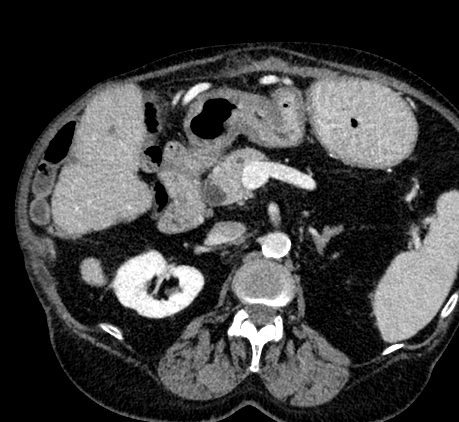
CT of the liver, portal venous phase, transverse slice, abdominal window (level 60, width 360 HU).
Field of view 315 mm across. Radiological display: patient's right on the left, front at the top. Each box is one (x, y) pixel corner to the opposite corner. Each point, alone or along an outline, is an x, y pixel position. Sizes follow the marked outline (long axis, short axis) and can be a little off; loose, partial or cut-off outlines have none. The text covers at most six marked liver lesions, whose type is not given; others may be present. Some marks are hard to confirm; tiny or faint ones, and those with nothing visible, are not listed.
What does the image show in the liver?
Hypoattenuating lesion in the right liver lobe, about 3 mm. At this size it is too small to characterize.
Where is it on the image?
Outline: 111,128 113,128 113,131 110,131.